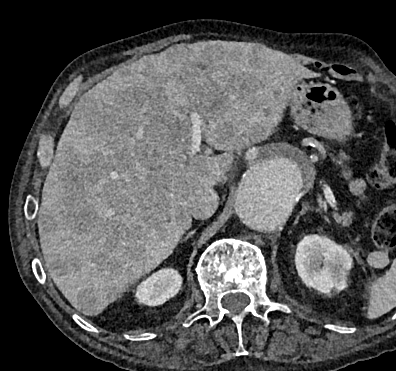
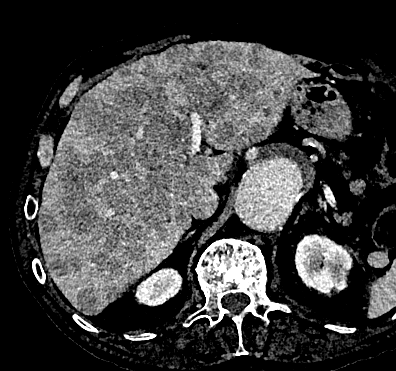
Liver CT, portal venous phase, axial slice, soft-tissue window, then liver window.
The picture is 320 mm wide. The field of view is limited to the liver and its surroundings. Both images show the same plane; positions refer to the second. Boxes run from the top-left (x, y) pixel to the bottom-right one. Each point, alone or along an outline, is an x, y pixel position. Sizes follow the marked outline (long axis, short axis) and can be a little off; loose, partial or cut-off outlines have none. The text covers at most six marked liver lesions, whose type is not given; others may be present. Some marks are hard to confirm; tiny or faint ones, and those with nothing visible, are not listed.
Description: This slice shows at least nine marked areas that join into one lesion outside it. (1a) Large hypoattenuating part, in the liver, at (209, 72). (1b) Mildly hypoattenuating part, 25 by 20 mm, in the right liver lobe, within (105, 180) to (133, 206). (1c) Round hypoattenuating part, 21 by 18 mm, in the right hepatic lobe, posteriorly, abutting the liver capsule, within (76, 289) to (100, 313). (1d) 23 by 18 mm hypoattenuating part in the left liver lobe, within (214, 122) to (240, 143). (1e) 25 by 15 mm oval hypoattenuating part in the right lobe, posteriorly, within (49, 258) to (79, 275). (1f) Hypoattenuating part, in the left hepatic lobe, at (258, 132). Part 1a's attenuation is about 70 HU; the adjacent liver is about 90 HU. It could be a cluster of lesions or two adjacent lesions that have merged.